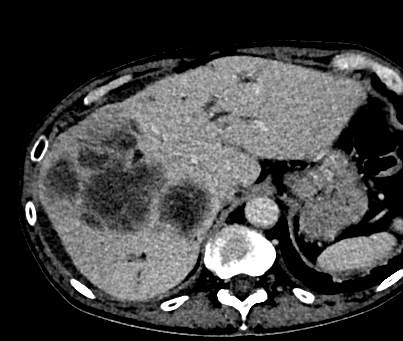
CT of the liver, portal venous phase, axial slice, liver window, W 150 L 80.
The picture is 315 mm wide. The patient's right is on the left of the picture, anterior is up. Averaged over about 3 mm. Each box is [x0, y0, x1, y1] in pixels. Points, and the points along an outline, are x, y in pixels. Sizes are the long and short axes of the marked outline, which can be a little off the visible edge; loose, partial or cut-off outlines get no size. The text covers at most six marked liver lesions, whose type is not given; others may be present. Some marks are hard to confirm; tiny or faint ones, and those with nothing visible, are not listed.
One marked liver lesion appears as two separate parts on this slice. (1a) Lobulated poorly enhancing, hypoattenuating part in the right liver lobe, 95 by 88 mm overall, within [43, 119, 163, 231]. (1b) 44 by 42 mm round hypoattenuating, poorly enhancing part mostly in the right hepatic lobe, within [157, 180, 209, 236]. Part 1a's attenuation is about 40 HU; the adjacent liver is about 85 HU. Its outline is notched, as when neighboring lesions touch.